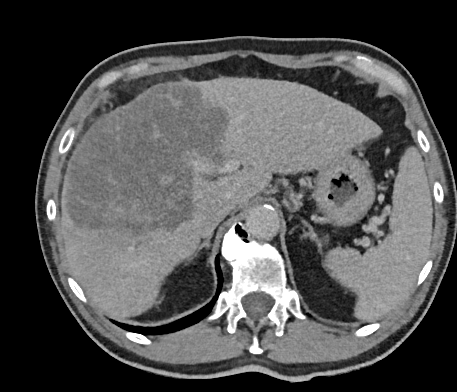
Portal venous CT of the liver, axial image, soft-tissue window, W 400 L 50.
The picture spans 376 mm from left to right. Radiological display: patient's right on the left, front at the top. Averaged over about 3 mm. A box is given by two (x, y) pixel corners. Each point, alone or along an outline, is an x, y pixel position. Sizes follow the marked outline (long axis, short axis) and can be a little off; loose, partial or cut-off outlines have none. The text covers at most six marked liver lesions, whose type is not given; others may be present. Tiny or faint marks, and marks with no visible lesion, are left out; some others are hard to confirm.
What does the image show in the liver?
There is a hypoattenuating, poorly enhancing lesion mainly in the right lobe, measuring about 156 by 110 mm.
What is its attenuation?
It is hypoattenuating to the liver parenchyma by about 45 HU (35 versus 80 HU).
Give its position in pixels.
Location on the image: (65, 83)-(228, 236).